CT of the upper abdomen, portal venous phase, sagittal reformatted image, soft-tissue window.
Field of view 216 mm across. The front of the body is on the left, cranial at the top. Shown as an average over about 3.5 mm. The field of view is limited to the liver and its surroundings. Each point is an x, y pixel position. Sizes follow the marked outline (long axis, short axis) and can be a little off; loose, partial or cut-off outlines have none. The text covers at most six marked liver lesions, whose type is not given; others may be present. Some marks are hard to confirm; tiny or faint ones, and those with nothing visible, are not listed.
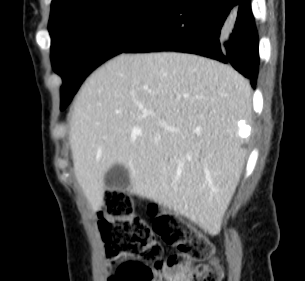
Findings: This plane shows two marked liver lesions. (1) 1.3 x 1.0 cm markedly hyperattenuating lesion in the right hepatic lobe, toward the back, at (244, 129). (2) 0.6 x 0.4 cm hypoattenuating focal lesion in the right lobe, toward the back, at (244, 146). Lesion 2 is too small to characterize. A markedly hyperattenuating focus of over 1000 HU lies within lesion 1.
Summary: Two liver lesions in the right lobe, the largest 1.3 cm on this plane.